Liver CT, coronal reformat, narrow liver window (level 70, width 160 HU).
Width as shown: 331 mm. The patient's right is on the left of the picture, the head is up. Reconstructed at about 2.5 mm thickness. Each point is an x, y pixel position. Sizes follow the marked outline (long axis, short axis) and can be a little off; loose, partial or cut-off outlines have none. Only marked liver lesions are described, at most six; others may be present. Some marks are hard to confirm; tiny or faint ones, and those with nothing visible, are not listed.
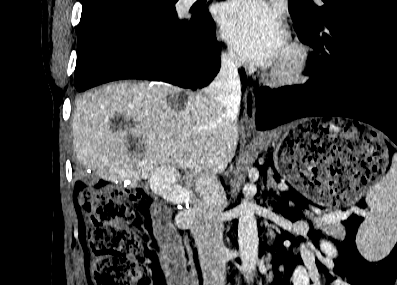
On this image: Two focal liver lesions are marked on this plane. (1) Lobulated hypoattenuating mass lesion, 44 by 20 mm overall, in the right liver lobe, at (135, 143). (2) 19 by 18 mm round hypoattenuating focal lesion in the right hepatic lobe, at (177, 101). Lesion 1 is hypoattenuating to the liver parenchyma by about 40 HU (55 versus 95 HU). It could be a cluster of lesions or two adjacent lesions that have merged.
Conclusion: Two liver lesions in the right lobe, the largest 4.4 cm on this plane.